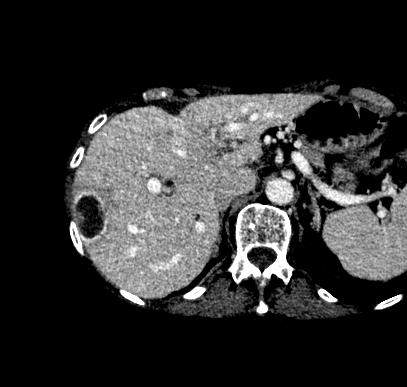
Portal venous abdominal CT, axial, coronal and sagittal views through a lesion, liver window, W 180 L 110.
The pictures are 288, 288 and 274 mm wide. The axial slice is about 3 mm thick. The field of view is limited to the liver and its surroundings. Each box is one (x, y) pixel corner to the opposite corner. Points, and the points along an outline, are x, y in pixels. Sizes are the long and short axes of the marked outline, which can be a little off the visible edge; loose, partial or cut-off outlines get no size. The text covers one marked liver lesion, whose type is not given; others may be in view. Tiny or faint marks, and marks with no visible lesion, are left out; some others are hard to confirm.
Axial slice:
This slice shows a hypoattenuating mass lesion in the right liver lobe, about 30 x 21 mm. It is hypoattenuating to the liver parenchyma by about 90 HU (30 versus 120 HU). It enhances only in part, measuring from about 15 to 80 HU. Its margin is well defined. Position: (75, 196) to (103, 237).
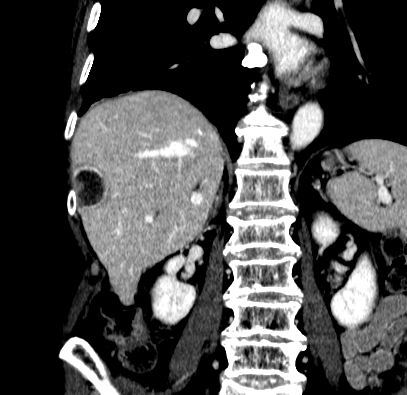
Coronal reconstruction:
26 x 21 mm. Its bounding box is (75, 170) to (103, 204).
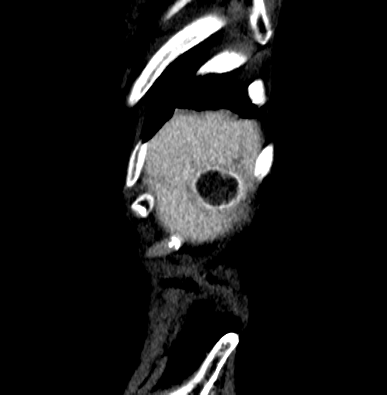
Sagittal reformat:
30 x 25 mm. Position: (196, 170) to (237, 204).
IMPRESSION: The lesion has a longest axial diameter of 30 mm over all slices, spans 25 mm from top to bottom and holds about 7.9 mL.